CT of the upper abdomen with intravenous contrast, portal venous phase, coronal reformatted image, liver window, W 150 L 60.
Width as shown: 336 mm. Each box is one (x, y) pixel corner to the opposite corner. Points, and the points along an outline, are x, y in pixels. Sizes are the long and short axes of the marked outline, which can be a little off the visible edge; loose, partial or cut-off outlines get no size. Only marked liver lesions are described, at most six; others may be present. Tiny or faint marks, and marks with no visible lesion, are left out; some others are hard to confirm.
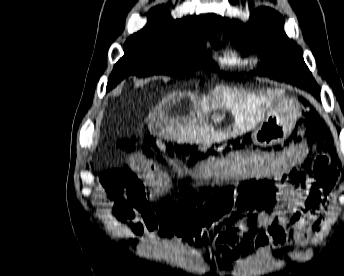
- Findings: Two focal liver lesions are marked on this plane. (1) Hypoattenuating mass in the left lobe, at (179, 105). (2) 2.9 x 2.3 cm hypoattenuating lesion in the left liver lobe, within (206, 106) to (233, 130).
- Appearance: Lesion 1's attenuation is about 25 HU; the adjacent liver is about 60 HU.
- Impression: Two liver lesions in the left lobe on this plane.